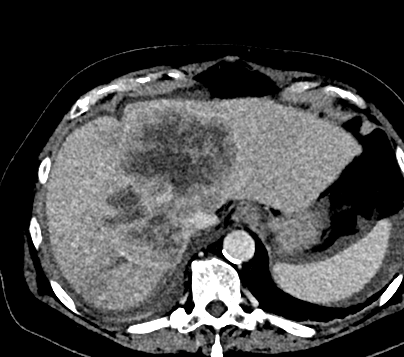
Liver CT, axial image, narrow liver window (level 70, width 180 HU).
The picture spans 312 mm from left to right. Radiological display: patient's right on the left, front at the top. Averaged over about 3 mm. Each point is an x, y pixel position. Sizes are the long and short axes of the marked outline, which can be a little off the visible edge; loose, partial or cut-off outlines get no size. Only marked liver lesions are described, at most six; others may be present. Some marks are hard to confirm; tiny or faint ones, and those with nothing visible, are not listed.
Hypoattenuating lesion in the liver, about 121 by 90 mm overall. It measures about 50 HU against about 85 HU in the liver around it. Its attenuation is heterogeneous, from about 25 to 80 HU. Its outline is notched, as when neighboring lesions touch.